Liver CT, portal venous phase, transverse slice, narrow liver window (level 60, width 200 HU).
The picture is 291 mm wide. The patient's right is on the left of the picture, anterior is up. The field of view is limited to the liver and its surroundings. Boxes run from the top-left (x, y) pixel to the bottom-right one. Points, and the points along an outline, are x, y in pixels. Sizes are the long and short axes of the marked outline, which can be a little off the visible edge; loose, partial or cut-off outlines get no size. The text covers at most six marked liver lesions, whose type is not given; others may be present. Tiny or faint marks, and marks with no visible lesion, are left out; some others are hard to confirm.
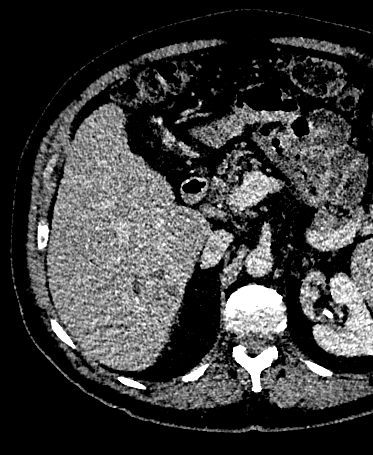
Description: A heterogeneously enhancing mass is seen in the right lobe. It enhances only in part, measuring from about 20 to 100 HU. Position: (152, 289).
Conclusion: Heterogeneously enhancing mass in the right lobe on this slice.